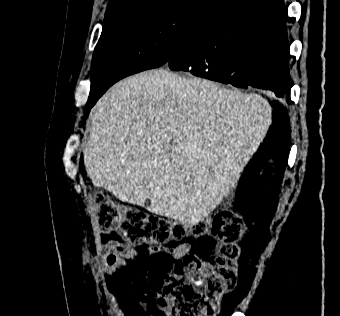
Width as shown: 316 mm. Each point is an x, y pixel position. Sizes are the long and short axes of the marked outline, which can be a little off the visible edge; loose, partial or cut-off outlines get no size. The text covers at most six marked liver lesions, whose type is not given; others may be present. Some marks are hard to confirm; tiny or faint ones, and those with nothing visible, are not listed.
Liver CT, sagittal reformat, liver window.
Hypoattenuating lesion in the right liver lobe, about 8 mm. At this size it is too small to characterize. It lies at (147, 202).